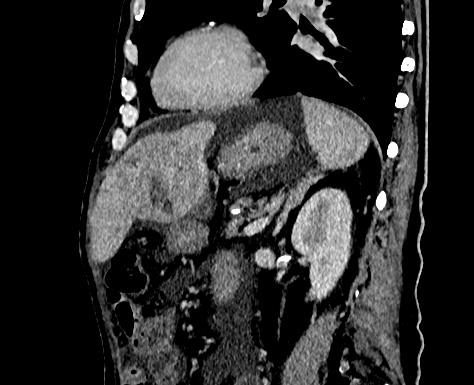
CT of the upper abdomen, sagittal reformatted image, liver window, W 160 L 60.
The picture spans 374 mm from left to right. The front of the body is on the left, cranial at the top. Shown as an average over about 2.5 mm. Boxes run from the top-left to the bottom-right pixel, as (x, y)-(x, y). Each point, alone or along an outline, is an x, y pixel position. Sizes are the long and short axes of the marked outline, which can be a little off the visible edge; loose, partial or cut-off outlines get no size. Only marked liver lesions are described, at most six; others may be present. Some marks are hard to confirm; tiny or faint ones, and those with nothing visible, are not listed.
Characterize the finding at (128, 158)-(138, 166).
Hypoattenuating focal lesion in the left lobe, about 8 mm.
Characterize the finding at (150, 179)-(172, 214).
Hypoattenuating lesion in the left liver lobe, about 31 x 14 mm. Its attenuation is about 30 HU; the adjacent liver is about 60 HU.